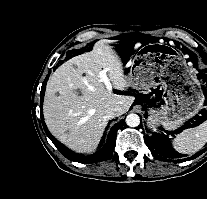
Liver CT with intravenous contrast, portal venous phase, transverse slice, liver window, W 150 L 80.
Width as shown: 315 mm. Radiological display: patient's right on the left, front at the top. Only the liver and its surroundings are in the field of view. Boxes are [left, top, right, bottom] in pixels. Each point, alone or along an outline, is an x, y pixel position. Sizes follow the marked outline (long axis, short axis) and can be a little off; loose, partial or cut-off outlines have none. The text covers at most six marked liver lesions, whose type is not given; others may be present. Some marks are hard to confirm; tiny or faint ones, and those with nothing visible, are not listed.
- Findings: Five focal liver lesions are marked on this slice. (1) Rounded hypoattenuating lesion, 15 by 13 mm, in the right hepatic lobe, outline 77,88 81,89 81,91 82,92 82,94 79,96 78,95 76,95 73,91. (2) 8 mm hypoattenuating focal lesion in the right hepatic lobe, outline 56,92 58,92 59,93 59,95 56,95 55,94. (3) Hypoattenuating lesion, 6 mm, in the liver, outline 74,64 76,65 76,67 74,67 73,66. (4) 6 mm hypoattenuating lesion in the liver, within [82, 73, 85, 75]. (5) Hypoattenuating lesion in the right lobe, toward the back, at (67, 131). This slice passes near its lower end. Lesions 2 and 4 are too small to characterize.
- Appearance: Lesion 1 is hypoattenuating to the liver parenchyma by about 40 HU (70 versus 110 HU).
- Impression: Multiple liver lesions, up to 1.5 cm here. All are hypoattenuating to the liver.